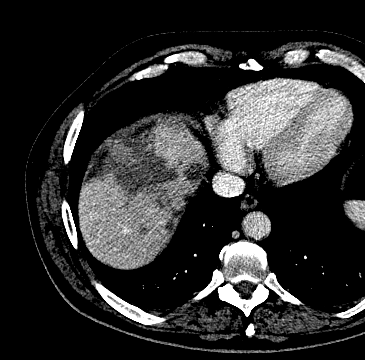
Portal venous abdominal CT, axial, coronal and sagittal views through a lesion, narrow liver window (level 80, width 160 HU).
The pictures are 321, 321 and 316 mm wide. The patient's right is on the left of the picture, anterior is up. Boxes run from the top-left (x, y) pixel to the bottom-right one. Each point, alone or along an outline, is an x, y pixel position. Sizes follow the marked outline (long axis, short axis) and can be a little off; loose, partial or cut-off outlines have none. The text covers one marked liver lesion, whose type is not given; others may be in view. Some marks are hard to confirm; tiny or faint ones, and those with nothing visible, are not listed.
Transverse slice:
This slice shows a hypoattenuating focal lesion in the liver, about 19 by 16 mm. Its attenuation is about 30 HU; the adjacent liver is about 80 HU. Its bounding box is (183, 163) to (203, 180).
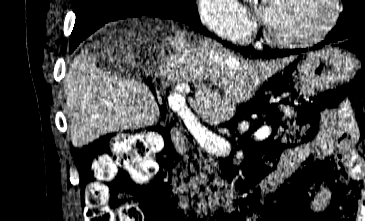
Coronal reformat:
Location on the image: (193, 39).
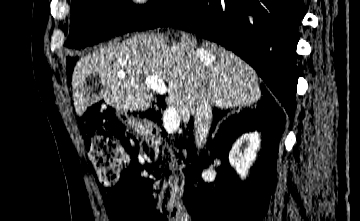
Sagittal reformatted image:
15 by 15 mm. Its bounding box is (164, 31) to (180, 45).
Conclusion: Hypoattenuating focal lesion in the liver.